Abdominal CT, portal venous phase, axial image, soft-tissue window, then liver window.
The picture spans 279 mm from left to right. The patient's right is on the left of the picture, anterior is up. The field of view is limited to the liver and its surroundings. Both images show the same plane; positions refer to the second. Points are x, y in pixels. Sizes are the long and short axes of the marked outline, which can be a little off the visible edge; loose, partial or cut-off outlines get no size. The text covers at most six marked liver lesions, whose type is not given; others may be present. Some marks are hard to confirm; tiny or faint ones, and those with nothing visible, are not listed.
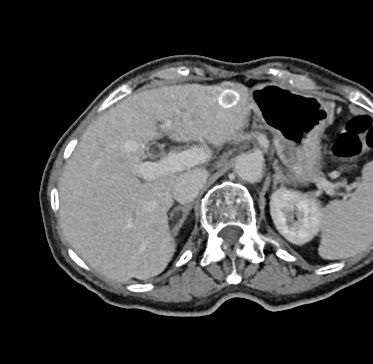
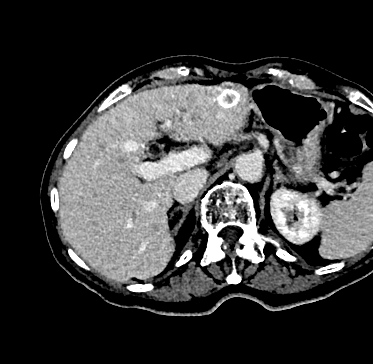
- Findings: A hyperattenuating lesion is seen in the left hepatic lobe, subcapsular.
- Appearance: It measures about 130 HU against about 105 HU in the liver around it.
- Position: (228, 97).
- Impression: Hyperattenuating lesion in the left hepatic lobe.